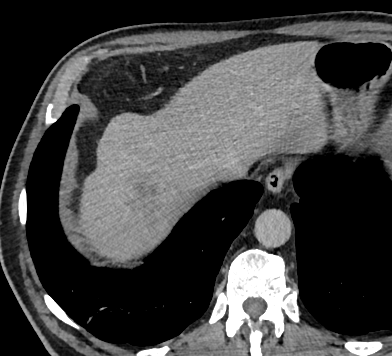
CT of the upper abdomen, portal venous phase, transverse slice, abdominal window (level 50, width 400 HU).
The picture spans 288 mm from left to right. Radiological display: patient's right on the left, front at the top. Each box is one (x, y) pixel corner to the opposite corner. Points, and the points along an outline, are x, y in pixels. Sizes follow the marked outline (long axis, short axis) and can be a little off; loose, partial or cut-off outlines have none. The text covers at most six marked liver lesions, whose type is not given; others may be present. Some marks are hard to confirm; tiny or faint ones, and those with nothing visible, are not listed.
Hypoattenuating, poorly enhancing focal lesion in the right liver lobe. It is larger on the slices below. It measures about 45 HU against about 75 HU in the liver around it. It lies at (144, 188).